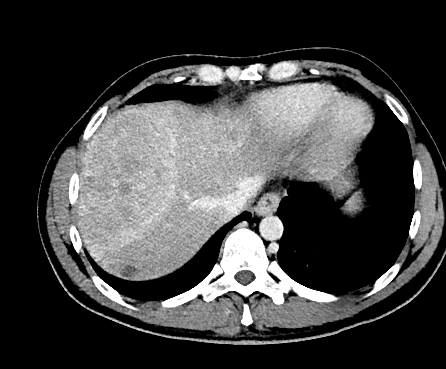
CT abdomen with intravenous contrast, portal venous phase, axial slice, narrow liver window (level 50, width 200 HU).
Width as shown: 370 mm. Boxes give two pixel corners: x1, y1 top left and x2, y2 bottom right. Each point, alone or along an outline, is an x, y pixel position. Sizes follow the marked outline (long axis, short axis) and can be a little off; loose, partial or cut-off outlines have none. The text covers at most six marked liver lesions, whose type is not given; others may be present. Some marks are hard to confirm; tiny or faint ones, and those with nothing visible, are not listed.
Findings: This slice shows at least three marked liver lesions. (1) 126 by 69 mm oval nearly isoattenuating mass lesion mostly in the right hepatic lobe, within x1=80 y1=103 x2=175 y2=242. (2) Round hypoattenuating lesion, 13 by 11 mm, in the right liver lobe, posteriorly, within x1=122 y1=265 x2=136 y2=277. (3) Hypoattenuating lesion in the left hepatic lobe, at (216, 113). It is larger on the slices below. Lesion 1's attenuation is about 85 HU; the adjacent liver is about 90 HU.
Conclusion: Multiple liver lesions in both lobes, up to 12.6 cm here.